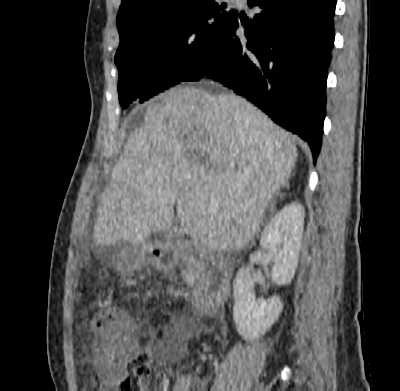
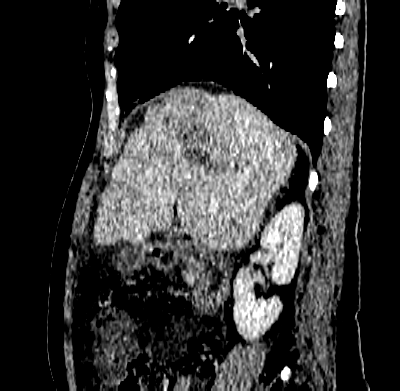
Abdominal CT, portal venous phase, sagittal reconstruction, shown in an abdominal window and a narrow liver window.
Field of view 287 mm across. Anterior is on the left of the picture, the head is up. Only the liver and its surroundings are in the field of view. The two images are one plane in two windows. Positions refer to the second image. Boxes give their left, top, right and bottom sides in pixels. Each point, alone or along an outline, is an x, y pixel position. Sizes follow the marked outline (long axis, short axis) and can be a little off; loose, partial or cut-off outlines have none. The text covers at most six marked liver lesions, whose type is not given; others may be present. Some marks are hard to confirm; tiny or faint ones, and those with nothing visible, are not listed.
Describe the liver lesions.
This plane shows a hypoattenuating lesion in the liver.
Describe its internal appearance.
It is hypoattenuating to the liver parenchyma by about 20 HU (70 versus 90 HU). It is partially enhancing, ranging from about 35 to 95 HU.
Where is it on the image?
Position: (193, 123).